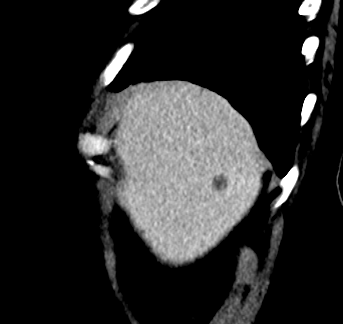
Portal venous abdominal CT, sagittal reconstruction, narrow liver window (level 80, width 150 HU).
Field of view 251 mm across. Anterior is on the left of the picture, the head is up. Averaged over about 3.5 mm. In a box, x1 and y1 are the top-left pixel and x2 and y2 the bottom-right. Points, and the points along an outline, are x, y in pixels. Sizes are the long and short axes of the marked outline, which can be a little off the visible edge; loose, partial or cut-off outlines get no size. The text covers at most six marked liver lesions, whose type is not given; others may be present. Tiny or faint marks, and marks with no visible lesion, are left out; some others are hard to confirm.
A rounded hypoattenuating lesion is seen in the right liver lobe; it measures about 13 x 12 mm on this plane. It is hypoattenuating to the liver parenchyma by about 50 HU (60 versus 110 HU). Its bounding box is x1=212 y1=174 x2=227 y2=191.